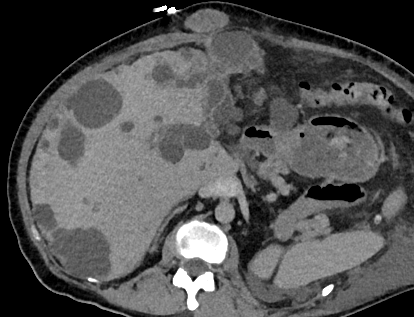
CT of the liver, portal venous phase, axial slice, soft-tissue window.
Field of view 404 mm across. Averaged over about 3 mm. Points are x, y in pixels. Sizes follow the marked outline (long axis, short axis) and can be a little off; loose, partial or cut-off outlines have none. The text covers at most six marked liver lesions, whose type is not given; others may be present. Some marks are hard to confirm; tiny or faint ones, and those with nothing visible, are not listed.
This slice shows at least 11 marked areas, which belong to at least two liver lesions. (1a) Large hypoattenuating part in the left liver lobe, abutting the liver capsule, at (202, 76). (1b) Lobulated hypoattenuating part, 95 x 52 mm overall, in the right hepatic lobe, at (79, 250). (1c) 58 x 48 mm hypoattenuating part mostly in the right hepatic lobe, at (95, 103). (1d) Hypoattenuating part, 50 x 39 mm, mainly in the left lobe, at (176, 137). (1e) Hypoattenuating part, 38 x 27 mm, in the right liver lobe, at (70, 147). (1f) 29 x 28 mm round hypoattenuating part in the left hepatic lobe, at (282, 115). Part 1a measures about 20 HU against about 75 HU in the liver around it. Its attenuation is heterogeneous, from about 0 to 55 HU. Its outline is notched, as when neighboring lesions touch.